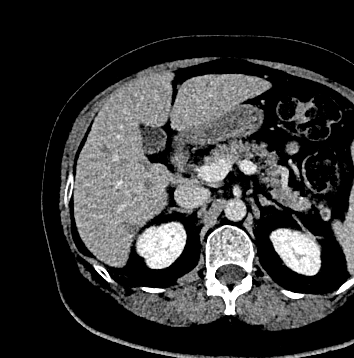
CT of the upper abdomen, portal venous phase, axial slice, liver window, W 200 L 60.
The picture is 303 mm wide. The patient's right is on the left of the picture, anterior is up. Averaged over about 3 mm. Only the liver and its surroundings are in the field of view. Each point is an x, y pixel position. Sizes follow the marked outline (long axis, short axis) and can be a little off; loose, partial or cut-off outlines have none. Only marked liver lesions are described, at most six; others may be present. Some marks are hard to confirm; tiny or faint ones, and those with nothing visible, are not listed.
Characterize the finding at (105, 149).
Hypoattenuating focal lesion in the right liver lobe. This slice passes near its lower end.
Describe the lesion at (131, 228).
Rounded hypoattenuating lesion in the right hepatic lobe, posteriorly, about 1.0 x 0.9 cm. It is hypoattenuating to the liver parenchyma by about 30 HU (50 versus 80 HU).
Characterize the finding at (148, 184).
Hypoattenuating lesion in the right lobe, about 0.8 cm.